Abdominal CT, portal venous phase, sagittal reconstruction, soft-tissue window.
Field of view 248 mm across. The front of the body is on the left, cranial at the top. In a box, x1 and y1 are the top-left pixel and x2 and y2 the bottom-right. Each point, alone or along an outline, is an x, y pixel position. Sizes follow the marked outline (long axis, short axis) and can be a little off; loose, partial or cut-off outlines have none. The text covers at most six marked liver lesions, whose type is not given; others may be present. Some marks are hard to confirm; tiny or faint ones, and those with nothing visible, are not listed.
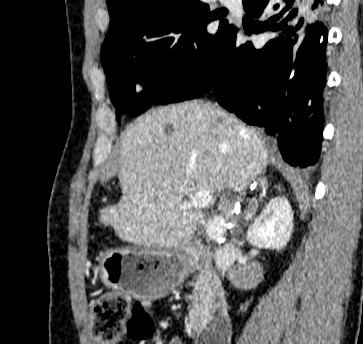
Description: This plane shows a hypoattenuating focal lesion in the liver, about 0.8 cm. It is too small to characterize. Position: x1=164 y1=123 x2=173 y2=134.
Summary: Hypoattenuating focal lesion in the liver, 8 mm on this plane.